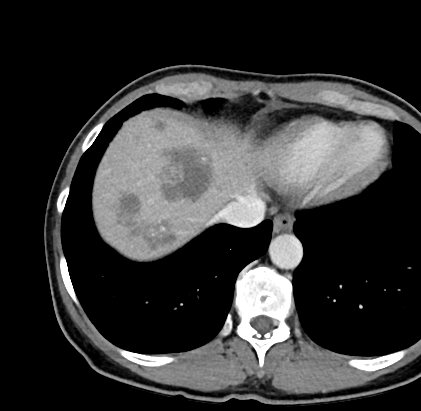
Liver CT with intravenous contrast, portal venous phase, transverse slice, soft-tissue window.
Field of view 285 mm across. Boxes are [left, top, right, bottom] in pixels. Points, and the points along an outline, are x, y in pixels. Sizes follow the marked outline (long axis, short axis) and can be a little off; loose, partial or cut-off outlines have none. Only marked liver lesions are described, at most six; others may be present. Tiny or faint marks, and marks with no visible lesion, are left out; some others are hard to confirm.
- Findings: There are four marked areas on this slice; they are parts of three liver lesions. (1) Round hypoattenuating lesion, 42 x 39 mm, in the liver, outline 183,146 197,148 205,151 209,155 212,169 211,181 208,188 195,200 188,198 169,200 163,194 160,179 160,173 165,163 164,151 173,147. (2a) Hypoattenuating part, 29 x 16 mm, in the right liver lobe, outline 123,194 133,194 139,200 139,211 135,219 139,227 139,231 136,234 131,234 129,228 118,219 117,208 119,199. (2b) Hypoattenuating part, in the right liver lobe, at (161, 234). (3) Hypoattenuating focal lesion, 8 mm, in the liver, outline 158,120 164,123 164,128 162,130 157,130 154,127 155,122.
- Appearance: Lesion 1 measures about 55 HU against about 110 HU in the liver around it. It enhances only in part, measuring from about 35 to 95 HU.
- Impression: Multiple liver lesions, up to 4.2 cm here. All are hypoattenuating to the liver.